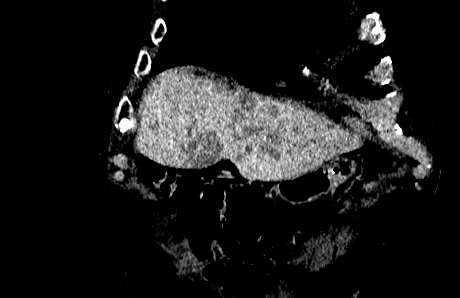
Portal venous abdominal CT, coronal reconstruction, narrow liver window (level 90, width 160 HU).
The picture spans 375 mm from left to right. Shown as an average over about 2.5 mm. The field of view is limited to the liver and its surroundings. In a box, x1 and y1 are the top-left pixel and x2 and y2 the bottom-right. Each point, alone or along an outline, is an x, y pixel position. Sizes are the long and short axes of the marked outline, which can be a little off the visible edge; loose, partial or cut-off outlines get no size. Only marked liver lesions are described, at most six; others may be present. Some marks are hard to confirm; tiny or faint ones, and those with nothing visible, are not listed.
Description: This plane shows four marked areas, which belong to three liver lesions. (1a) Mildly hypoattenuating part in the left lobe, at (252, 121). (2) Round hypoattenuating mass, 33 x 28 mm, mostly in the left hepatic lobe, within x1=186 y1=131 x2=222 y2=166. (3) Hypoattenuating lesion in the liver, at (155, 126). This plane passes near its edge. (1b) Hypoattenuating part, 6 mm, in the left liver lobe, within x1=292 y1=126 x2=298 y2=132. Part 1a measures about 95 HU against about 110 HU in the liver around it. It may consist of adjoining lesions.
IMPRESSION: Multiple liver lesions. All are hypoattenuating to the liver.